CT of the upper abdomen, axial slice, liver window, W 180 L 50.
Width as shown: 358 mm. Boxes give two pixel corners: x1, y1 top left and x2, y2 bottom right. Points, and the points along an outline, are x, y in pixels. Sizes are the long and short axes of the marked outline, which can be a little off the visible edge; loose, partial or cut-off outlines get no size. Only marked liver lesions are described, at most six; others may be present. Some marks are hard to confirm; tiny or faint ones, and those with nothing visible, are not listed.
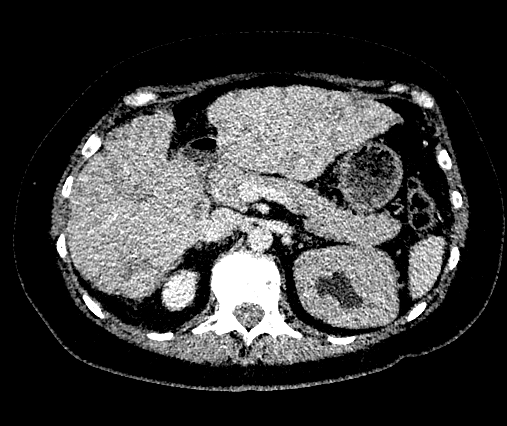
- Findings: At least two marked liver lesions are seen on this slice. (1) Hypoattenuating lesion in the right hepatic lobe, at (126, 269). (2) Hypoattenuating focal lesion in the liver, at (198, 210).
- Appearance: Lesion 1's attenuation is about 60 HU; the adjacent liver is about 80 HU.
- Impression: Multiple liver lesions.